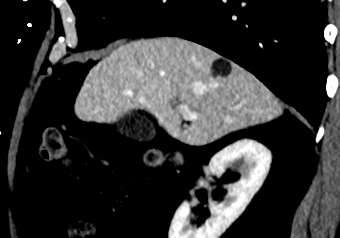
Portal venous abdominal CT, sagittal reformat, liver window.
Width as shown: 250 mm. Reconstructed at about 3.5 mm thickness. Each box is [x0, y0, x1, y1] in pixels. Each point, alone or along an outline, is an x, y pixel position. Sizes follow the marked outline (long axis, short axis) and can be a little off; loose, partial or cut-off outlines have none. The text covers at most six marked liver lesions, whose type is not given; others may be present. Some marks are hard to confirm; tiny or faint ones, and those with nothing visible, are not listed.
Description: A round hypoattenuating focal lesion is seen in the right liver lobe, subcapsular; it measures about 16 by 15 mm on this plane. It measures about 10 HU against about 110 HU in the liver around it. It is well circumscribed. Its bounding box is [211, 58, 230, 76].
Impression: Round hypoattenuating focal lesion in the right liver lobe, up to 1.6 cm here.